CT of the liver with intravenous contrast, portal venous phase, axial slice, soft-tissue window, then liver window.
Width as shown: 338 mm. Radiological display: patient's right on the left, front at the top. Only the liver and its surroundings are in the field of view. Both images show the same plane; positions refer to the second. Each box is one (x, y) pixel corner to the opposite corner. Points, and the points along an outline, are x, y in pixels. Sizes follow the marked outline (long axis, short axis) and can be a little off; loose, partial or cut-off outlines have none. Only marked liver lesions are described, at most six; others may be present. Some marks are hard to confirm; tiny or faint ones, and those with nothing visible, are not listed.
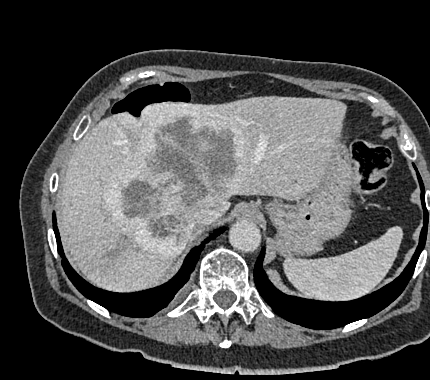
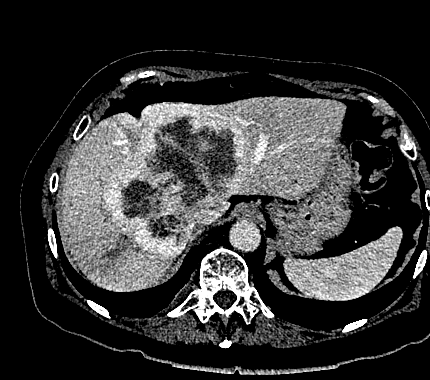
On this image: There is a large mass lesion with heterogeneous contrast enhancement in the liver. It is partially enhancing, ranging from about 20 to 150 HU. Position: (188, 155).
Conclusion: Large mass lesion with heterogeneous contrast enhancement in the liver on this slice.